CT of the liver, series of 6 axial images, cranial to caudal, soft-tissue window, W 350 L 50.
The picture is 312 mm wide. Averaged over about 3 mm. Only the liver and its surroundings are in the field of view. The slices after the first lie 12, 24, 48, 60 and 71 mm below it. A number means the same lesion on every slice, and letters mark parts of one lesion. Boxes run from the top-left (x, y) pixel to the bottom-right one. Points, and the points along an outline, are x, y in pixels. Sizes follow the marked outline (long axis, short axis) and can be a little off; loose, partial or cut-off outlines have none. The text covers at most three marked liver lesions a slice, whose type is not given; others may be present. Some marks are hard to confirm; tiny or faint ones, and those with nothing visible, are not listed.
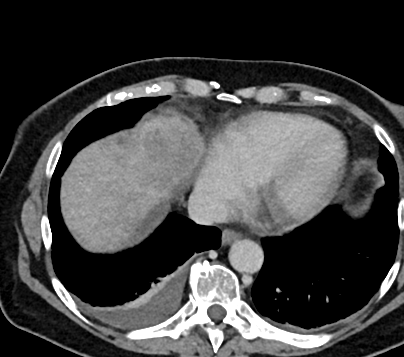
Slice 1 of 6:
(1) A hypoattenuating lesion is seen in the liver. This slice passes near its upper end. Its attenuation is about 60 HU; the adjacent liver is about 80 HU. It lies at (173, 154).
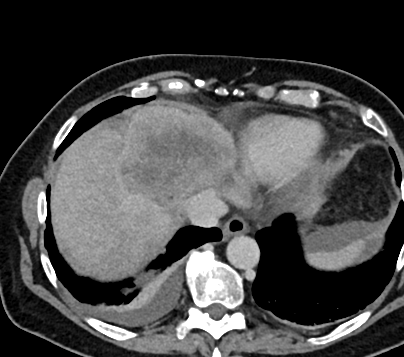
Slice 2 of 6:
(1) This slice shows a large hypoattenuating lesion in the liver. Its attenuation is about 55 HU; the adjacent liver is about 85 HU. Location on the image: (169, 156).
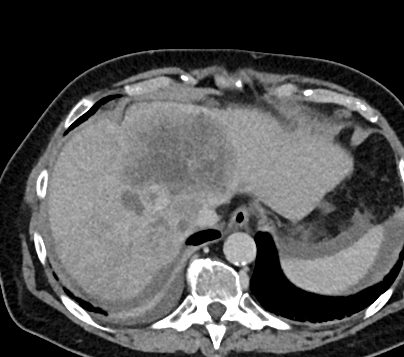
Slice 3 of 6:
(1) Large lobulated hypoattenuating mass lesion in the liver. Its attenuation is about 50 HU; the adjacent liver is about 85 HU. Its attenuation is heterogeneous, from about 25 to 80 HU. It lies at (171, 155).
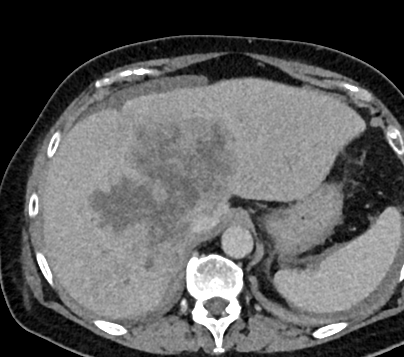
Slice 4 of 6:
(1) There is a lobulated hypoattenuating lesion in the liver, measuring about 12.8 x 8.3 cm overall. It is hypoattenuating to the liver parenchyma by about 45 HU (45 versus 90 HU). It is heterogeneous, ranging from about 20 to 75 HU. It lies within (90, 117) to (236, 269).
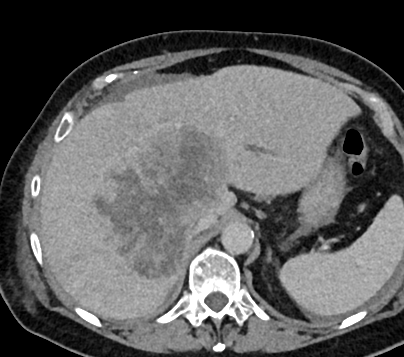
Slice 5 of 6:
(1) Hypoattenuating lesion in the liver, about 12.3 x 8.5 cm. It measures about 45 HU against about 90 HU in the liver around it. Location on the image: (94, 126) to (227, 278).
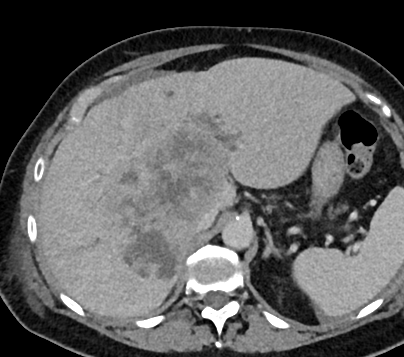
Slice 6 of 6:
This slice shows two marked liver lesions. (1) Lobulated hypoattenuating mass lesion, 12.1 x 7.5 cm overall, in the liver, within (104, 129) to (226, 279). (2) Hypoattenuating focal lesion, 0.6 cm, in the left liver lobe, within (166, 91) to (173, 97). At this size, lesion 2 is too small to characterize. Lesion 1 is hypoattenuating to the liver parenchyma by about 30 HU (60 versus 90 HU). It is heterogeneous, ranging from about 25 to 85 HU.
Impression: Two marked liver lesions are seen on these slices in both lobes.